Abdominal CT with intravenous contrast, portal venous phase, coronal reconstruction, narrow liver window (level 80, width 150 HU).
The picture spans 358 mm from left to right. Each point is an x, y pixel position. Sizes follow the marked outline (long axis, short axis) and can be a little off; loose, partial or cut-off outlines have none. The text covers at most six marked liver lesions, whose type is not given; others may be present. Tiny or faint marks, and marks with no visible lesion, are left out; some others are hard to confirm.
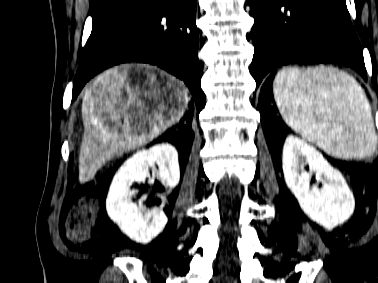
Large lobulated hypoattenuating mass lesion in the right liver lobe, subcapsular. Its attenuation is about 65 HU; the adjacent liver is about 100 HU. It enhances only in part, measuring from about 30 to 95 HU. It may consist of adjoining lesions. Location on the image: (149, 97).